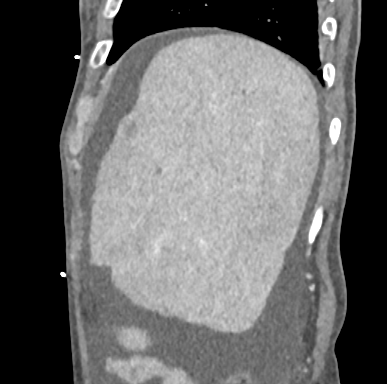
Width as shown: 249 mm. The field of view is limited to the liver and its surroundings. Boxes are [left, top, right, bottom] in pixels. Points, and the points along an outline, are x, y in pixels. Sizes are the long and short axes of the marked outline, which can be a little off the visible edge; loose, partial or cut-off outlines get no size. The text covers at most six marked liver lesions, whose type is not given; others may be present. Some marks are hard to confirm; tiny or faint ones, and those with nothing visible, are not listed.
Abdominal CT with intravenous contrast, portal venous phase, sagittal reconstruction, abdominal window (level 40, width 400 HU).
- Findings: Rounded hypoattenuating lesion in the right liver lobe, anteriorly, about 12 x 11 mm.
- Appearance: Its attenuation is about 75 HU; the adjacent liver is about 120 HU.
- Position: [122, 121, 137, 138].
- Impression: Rounded hypoattenuating lesion in the right liver lobe, 1.2 cm on this plane.